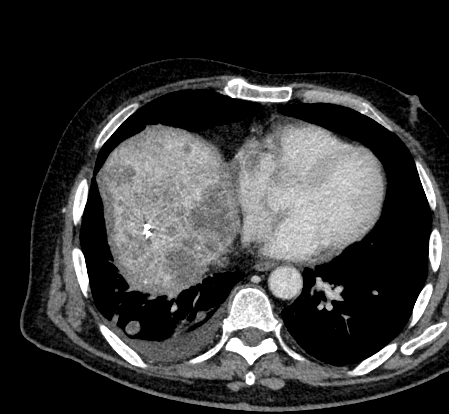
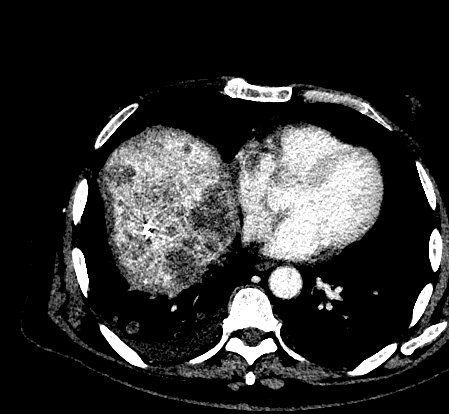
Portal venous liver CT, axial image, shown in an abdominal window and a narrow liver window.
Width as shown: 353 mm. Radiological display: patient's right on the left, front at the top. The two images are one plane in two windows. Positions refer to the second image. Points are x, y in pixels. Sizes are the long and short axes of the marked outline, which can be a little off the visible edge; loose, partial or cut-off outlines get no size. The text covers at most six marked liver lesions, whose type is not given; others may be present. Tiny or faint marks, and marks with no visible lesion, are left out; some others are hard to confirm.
Description: This slice shows three marked areas, which belong to two liver lesions. (1a) Large hypoattenuating part mostly in the right hepatic lobe, at (161, 235). (1b) Hypoattenuating part, in the right liver lobe, at (118, 173). (2) Hypoattenuating focal lesion, 6 mm, in the liver, at (187, 149). At this size, lesion 2 is too small to characterize. Part 1a's attenuation is about 85 HU; the adjacent liver is about 105 HU. Its attenuation is heterogeneous, from about 35 to 130 HU. A markedly hyperattenuating focus of over 1000 HU lies within it.
IMPRESSION: Multiple liver lesions. All are hypoattenuating to the liver.